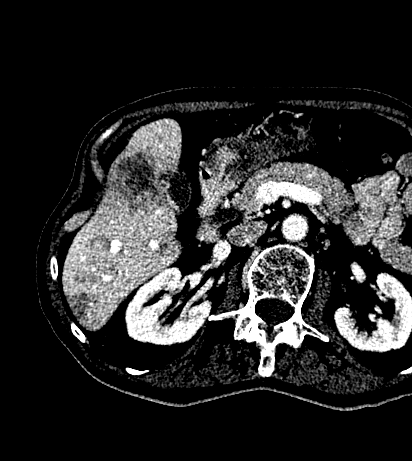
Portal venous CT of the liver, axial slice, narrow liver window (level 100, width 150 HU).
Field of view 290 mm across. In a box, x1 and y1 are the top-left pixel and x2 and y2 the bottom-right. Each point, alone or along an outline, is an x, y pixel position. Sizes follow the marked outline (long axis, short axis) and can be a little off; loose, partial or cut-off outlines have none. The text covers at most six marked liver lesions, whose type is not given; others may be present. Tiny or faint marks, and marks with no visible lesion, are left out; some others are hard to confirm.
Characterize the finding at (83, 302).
Hypoattenuating lesion in the right liver lobe, posteriorly, abutting the liver capsule. It is hypoattenuating to the liver parenchyma by about 35 HU (90 versus 125 HU). It shows heterogeneous contrast enhancement, from about 65 to 135 HU.
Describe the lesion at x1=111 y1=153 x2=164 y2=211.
Oval hypoattenuating mass lesion in the right hepatic lobe, about 44 x 33 mm. It measures about 70 HU against about 120 HU in the liver around it. It is partially enhancing, ranging from about 35 to 105 HU.